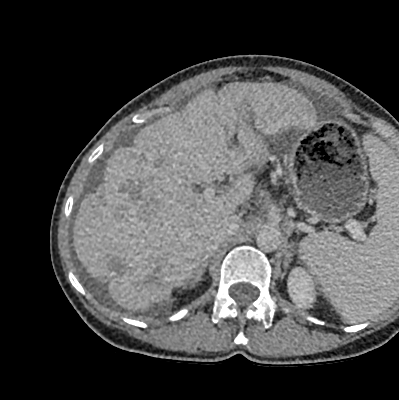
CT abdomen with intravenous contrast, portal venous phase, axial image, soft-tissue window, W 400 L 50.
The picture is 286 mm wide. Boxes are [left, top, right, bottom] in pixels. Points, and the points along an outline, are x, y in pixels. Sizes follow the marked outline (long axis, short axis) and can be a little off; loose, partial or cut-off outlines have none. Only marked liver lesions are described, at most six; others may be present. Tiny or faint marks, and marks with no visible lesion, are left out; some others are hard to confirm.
{"findings": "This slice shows at least three marked liver lesions. (1) Hypoattenuating lesion in the right lobe, at (137, 199). (2) Hypoattenuating, poorly enhancing lesion, in the right lobe, at (113, 263). (3) Hypoattenuating lesion, in the right lobe, at (152, 278).", "appearance": "Lesion 1 measures about 70 HU against about 95 HU in the liver around it. It enhances unevenly, from about 40 to 105 HU. It may consist of adjoining lesions.", "impression": "Multiple liver lesions in the right lobe. All are hypoattenuating to the liver."}